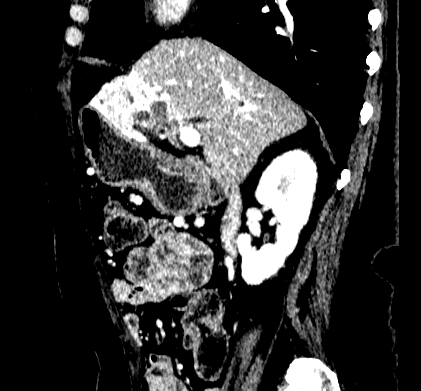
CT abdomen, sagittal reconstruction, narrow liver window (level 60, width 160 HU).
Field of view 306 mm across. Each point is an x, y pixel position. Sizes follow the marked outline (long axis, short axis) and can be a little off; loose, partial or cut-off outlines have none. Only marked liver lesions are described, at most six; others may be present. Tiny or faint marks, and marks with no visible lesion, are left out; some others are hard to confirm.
{"findings": "Two marked liver lesions are seen on this plane. (1) Oval hypoattenuating lesion, 1.5 x 1.1 cm, in the liver, at (159, 109). (2) Hypoattenuating lesion, in the liver, at (138, 127). This plane passes near its edge.", "appearance": "Lesion 1's attenuation is about 45 HU; the adjacent liver is about 100 HU.", "impression": "Two liver lesions on this plane."}